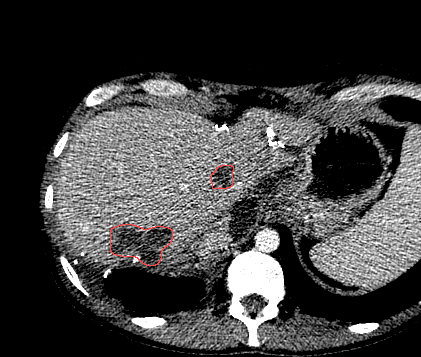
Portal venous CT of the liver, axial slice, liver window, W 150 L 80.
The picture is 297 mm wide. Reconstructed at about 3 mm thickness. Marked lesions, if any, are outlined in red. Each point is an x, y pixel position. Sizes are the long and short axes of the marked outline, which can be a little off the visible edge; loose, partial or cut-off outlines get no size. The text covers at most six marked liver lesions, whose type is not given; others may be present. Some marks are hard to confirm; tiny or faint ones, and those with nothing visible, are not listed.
On this image: Two marked liver lesions are seen on this slice. (1) Hypoattenuating, poorly enhancing lesion, 4.5 x 2.8 cm, in the liver, at (127, 240). (2) Ovoid hypoattenuating, poorly enhancing lesion, 1.9 x 1.4 cm, in the liver, at (222, 177). Lesion 1 measures about 40 HU against about 85 HU in the liver around it.
Summary: Multiple liver lesions, up to 4.5 cm here.